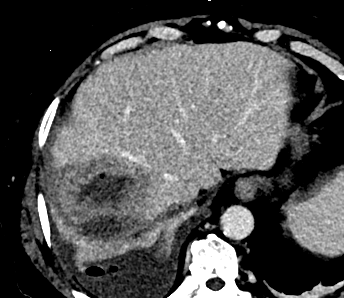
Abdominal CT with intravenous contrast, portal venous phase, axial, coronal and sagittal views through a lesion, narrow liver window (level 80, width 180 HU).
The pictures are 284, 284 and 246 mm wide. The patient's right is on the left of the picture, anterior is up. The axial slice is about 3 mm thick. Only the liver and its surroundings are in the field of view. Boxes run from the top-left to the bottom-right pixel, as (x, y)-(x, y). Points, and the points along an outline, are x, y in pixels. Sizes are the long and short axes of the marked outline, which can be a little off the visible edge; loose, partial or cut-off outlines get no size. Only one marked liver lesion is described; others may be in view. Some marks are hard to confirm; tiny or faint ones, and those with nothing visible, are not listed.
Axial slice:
There is a hypoattenuating mass in the right lobe, measuring about 89 x 73 mm. Its attenuation is about 60 HU; the adjacent liver is about 95 HU. It is partially enhancing, ranging from about 20 to 85 HU. Location on the image: (48, 155)-(152, 240).
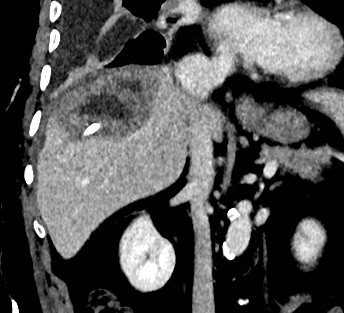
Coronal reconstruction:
94 x 61 mm. Its bounding box is (48, 64)-(157, 140).
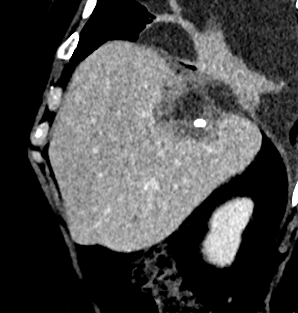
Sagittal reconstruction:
73 x 61 mm. Location on the image: (153, 66)-(240, 141).
Impression: The lesion is 9.4 x 7.3 x 6.8 cm in extent (transverse x anteroposterior x craniocaudal), about 190 mL.